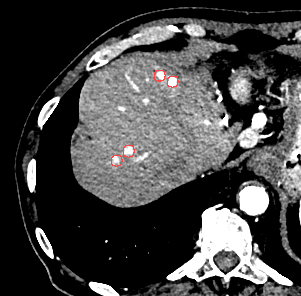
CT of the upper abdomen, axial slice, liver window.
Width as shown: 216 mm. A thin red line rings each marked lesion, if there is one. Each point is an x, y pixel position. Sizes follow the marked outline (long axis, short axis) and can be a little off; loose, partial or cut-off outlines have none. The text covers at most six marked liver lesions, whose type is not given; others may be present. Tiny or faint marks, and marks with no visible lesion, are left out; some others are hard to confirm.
This slice shows four marked areas, which belong to two liver lesions. (1a) 8 mm hyperattenuating part in the right liver lobe, at (128, 150). (1b) Hyperattenuating part, 8 mm, in the right liver lobe, at (116, 160). (2a) Hyperattenuating part, 8 mm, in the liver, at (159, 75). (2b) Hyperattenuating part, 8 mm, in the liver, at (172, 81).